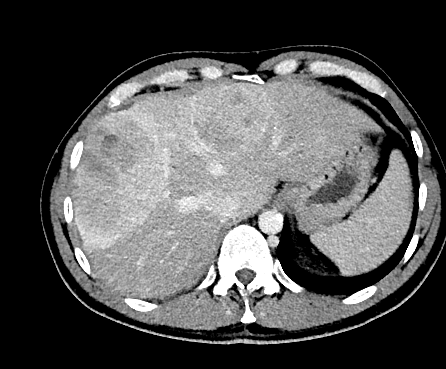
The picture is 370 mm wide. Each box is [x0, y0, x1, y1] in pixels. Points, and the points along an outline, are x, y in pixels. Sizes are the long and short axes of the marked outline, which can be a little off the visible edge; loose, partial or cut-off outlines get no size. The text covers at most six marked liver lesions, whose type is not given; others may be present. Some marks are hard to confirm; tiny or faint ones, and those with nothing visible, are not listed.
CT abdomen, portal venous phase, transverse slice, liver window.
Findings: This slice shows two marked liver lesions. (1) 111 by 70 mm oval faintly hyperattenuating mass in the right hepatic lobe, outline 124,115 141,116 147,119 157,130 162,148 161,186 152,208 141,220 128,226 117,238 107,242 98,242 86,237 79,230 75,221 78,173 83,156 92,146 92,140 97,130 108,121. (2) Large almost isoattenuating lesion mostly in the left hepatic lobe, at (225, 120). Lesion 1's attenuation is about 90 HU; the adjacent liver is about 80 HU.
Conclusion: Multiple liver lesions in both lobes.